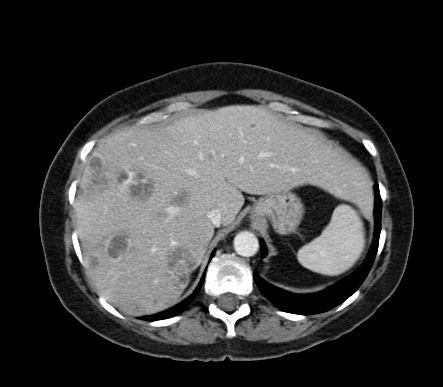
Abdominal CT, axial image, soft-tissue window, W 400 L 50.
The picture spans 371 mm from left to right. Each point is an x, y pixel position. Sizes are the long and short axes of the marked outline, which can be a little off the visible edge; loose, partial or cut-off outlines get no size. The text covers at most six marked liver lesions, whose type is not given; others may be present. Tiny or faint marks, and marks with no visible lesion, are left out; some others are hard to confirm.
Six focal liver lesions are marked on this slice. (1) Hypoattenuating mass lesion mostly in the right hepatic lobe, 61 by 30 mm overall, at (141, 188). (2) Hypoattenuating mass, 32 by 25 mm, in the liver, abutting the liver capsule, at (181, 262). (3) Hypoattenuating lesion, in the right lobe, at (120, 244). It is larger on the slices below. (4) Hypoattenuating lesion, 16 by 13 mm, in the liver, at (181, 199). (5) Hypoattenuating lesion, 10 by 10 mm, in the right lobe, posteriorly, at (93, 261). (6) 4 mm hypoattenuating focal lesion in the left lobe, at (252, 125). Lesion 6 is too small to characterize. Lesion 1's attenuation is about 60 HU; the adjacent liver is about 100 HU. It is heterogeneous, ranging from about 25 to 100 HU. It may consist of adjoining lesions.